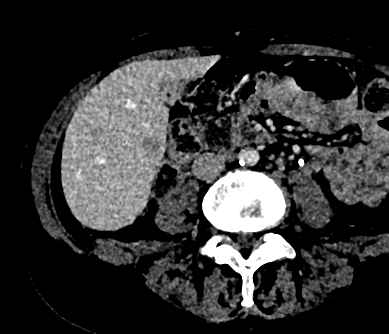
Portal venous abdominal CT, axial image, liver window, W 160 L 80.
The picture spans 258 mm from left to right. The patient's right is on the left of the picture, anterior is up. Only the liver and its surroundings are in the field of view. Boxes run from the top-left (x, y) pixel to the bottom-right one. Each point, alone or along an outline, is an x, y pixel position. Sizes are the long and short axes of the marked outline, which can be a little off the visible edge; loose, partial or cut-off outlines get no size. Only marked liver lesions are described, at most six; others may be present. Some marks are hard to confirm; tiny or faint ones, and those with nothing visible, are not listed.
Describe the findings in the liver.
There is a rounded hypoattenuating focal lesion in the right lobe, measuring about 13 x 11 mm.
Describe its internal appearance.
It is hypoattenuating to the liver parenchyma by about 25 HU (70 versus 95 HU).
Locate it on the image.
Its edge follows 147,137 155,137 159,141 160,146 157,151 148,152 142,146 143,140.